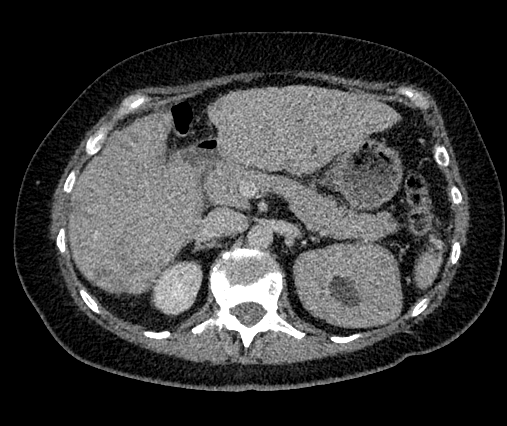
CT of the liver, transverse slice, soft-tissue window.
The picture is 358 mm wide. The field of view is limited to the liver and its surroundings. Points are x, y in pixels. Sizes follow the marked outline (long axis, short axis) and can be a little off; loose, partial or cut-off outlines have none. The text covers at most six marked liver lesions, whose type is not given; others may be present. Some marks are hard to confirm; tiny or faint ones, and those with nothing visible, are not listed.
A hypoattenuating lesion is seen in the right liver lobe, posteriorly. It measures about 60 HU against about 80 HU in the liver around it. It could be a cluster of lesions or two adjacent lesions that have merged. It lies at (101, 274).